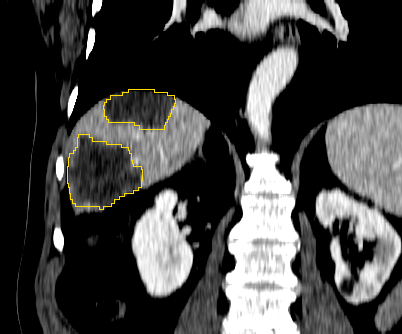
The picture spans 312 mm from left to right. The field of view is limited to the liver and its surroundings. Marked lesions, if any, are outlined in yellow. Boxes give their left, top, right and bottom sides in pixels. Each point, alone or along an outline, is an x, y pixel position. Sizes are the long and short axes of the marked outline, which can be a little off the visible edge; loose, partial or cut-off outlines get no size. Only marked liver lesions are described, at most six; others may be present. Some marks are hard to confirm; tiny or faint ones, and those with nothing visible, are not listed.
Portal venous abdominal CT, coronal reformat, liver window, W 160 L 80.
Description: This plane shows two marked areas that join into one lesion outside it. (1a) Hypoattenuating part, 62 x 58 mm, in the right lobe, subcapsular, at (98, 173). (1b) Hypoattenuating part, 55 x 31 mm, in the right hepatic lobe, at (150, 110). Part 1a is hypoattenuating to the liver parenchyma by about 60 HU (25 versus 85 HU).